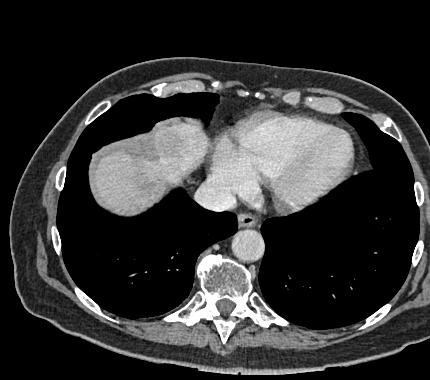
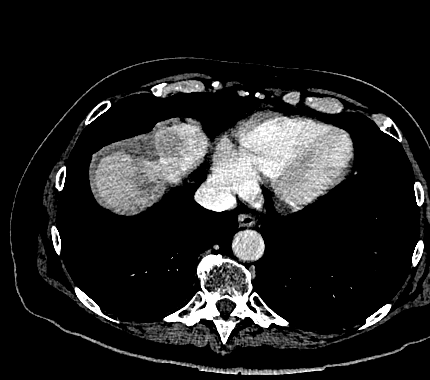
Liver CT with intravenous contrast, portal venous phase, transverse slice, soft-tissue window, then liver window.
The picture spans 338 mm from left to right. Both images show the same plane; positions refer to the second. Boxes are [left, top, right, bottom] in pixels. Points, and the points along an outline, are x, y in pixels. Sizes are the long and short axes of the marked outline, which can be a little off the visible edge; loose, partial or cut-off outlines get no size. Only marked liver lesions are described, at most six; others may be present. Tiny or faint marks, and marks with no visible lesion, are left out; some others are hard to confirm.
Description: This slice shows a hyperattenuating mass lesion in the liver. This slice passes near its upper end. Its attenuation is about 120 HU; the adjacent liver is about 90 HU. Location on the image: (180, 147).
Summary: Hyperattenuating mass lesion in the liver on this slice.